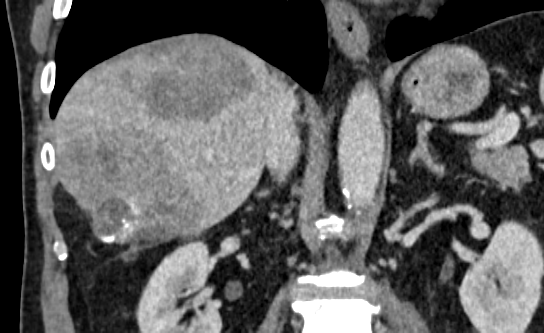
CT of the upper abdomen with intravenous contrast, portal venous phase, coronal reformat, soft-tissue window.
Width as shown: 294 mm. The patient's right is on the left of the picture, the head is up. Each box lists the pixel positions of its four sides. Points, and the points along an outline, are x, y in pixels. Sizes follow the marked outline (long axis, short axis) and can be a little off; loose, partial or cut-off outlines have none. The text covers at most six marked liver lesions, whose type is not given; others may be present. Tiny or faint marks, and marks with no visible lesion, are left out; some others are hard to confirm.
This plane shows three marked areas, which belong to two liver lesions. (1) 8.6 x 6.0 cm hypoattenuating mass lesion in the right hepatic lobe, subcapsular, within left=58, top=129, right=204, bottom=238. (2a) 6.2 x 4.8 cm poorly enhancing, hypoattenuating part in the right liver lobe, abutting the liver capsule, within left=140, top=35, right=253, bottom=121. (2b) 1.0 x 0.7 cm ovoid hypoattenuating, poorly enhancing part in the right lobe, within left=122, top=72, right=133, bottom=88. Lesion 1 measures about 65 HU against about 100 HU in the liver around it. It is partially enhancing, ranging from about 25 to 90 HU.